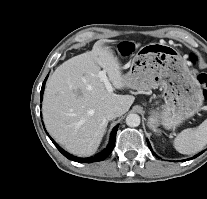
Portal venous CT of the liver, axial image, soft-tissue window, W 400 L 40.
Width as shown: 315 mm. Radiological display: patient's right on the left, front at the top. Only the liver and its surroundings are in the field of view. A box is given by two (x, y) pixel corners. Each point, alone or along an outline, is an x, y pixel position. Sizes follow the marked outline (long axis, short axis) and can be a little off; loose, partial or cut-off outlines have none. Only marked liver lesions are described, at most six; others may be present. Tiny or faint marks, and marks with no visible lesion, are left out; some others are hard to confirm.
This slice shows at least two marked liver lesions. (1) 16 x 13 mm hypoattenuating focal lesion in the right lobe, outline (77, 88) (80, 88) (81, 89) (82, 91) (82, 95) (81, 96) (77, 96) (73, 92) (73, 90). (2) Hypoattenuating focal lesion, 4 mm, in the liver, outline (83, 74) (84, 74) (84, 75) (83, 75). At this size, lesion 2 is too small to characterize. Lesion 1's attenuation is about 70 HU; the adjacent liver is about 110 HU.